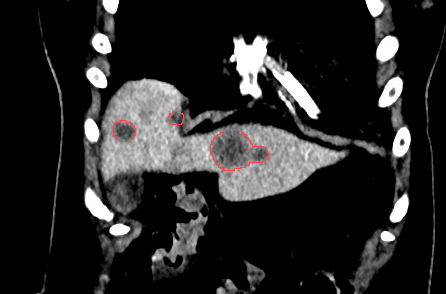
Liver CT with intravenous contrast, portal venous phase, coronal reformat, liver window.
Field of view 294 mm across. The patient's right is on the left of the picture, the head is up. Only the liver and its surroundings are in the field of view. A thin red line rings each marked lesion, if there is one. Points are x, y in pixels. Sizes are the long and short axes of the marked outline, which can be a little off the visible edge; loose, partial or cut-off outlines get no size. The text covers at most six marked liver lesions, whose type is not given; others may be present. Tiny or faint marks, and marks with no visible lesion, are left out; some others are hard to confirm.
Findings: Three focal liver lesions are marked on this plane. (1) 3.8 x 2.7 cm ovoid poorly enhancing, hypoattenuating lesion in the left hepatic lobe, at (231, 149). (2) 1.5 x 1.3 cm round hypoattenuating lesion in the liver, at (124, 131). (3) 1.0 x 0.8 cm round hypoattenuating lesion in the liver, at (176, 118). Lesion 1 measures about 50 HU against about 95 HU in the liver around it.
Summary: Three liver lesions, the largest 3.8 cm on this plane. All are hypoattenuating to the liver.